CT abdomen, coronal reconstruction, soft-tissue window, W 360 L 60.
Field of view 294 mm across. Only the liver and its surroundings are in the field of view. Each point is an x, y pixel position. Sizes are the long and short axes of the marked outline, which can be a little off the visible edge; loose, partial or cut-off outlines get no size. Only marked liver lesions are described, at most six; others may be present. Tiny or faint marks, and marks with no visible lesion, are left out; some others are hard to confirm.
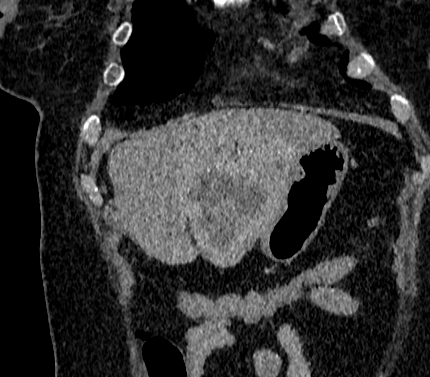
Description: Two marked liver lesions are seen on this plane. (1) Hypoattenuating lesion, 54 x 48 mm, in the left hepatic lobe, at (227, 201). (2) Hypoattenuating focal lesion, 8 mm, in the left liver lobe, at (280, 164). Lesion 1's attenuation is about 35 HU; the adjacent liver is about 70 HU. It is heterogeneous, ranging from about 5 to 70 HU.
IMPRESSION: Multiple liver lesions in the left lobe, up to 5.4 cm here.